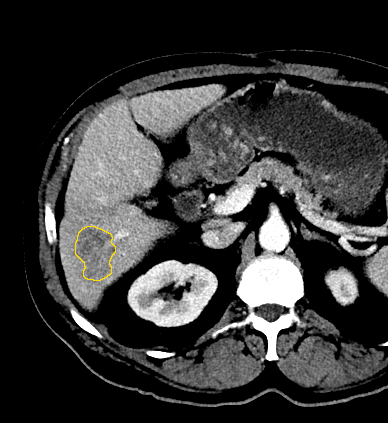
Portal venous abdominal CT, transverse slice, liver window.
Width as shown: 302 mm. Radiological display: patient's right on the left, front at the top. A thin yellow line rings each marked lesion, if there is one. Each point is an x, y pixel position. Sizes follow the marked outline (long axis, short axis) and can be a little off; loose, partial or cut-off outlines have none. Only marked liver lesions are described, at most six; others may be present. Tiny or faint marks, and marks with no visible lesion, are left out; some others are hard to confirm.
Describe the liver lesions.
Slightly hypoattenuating lesion in the right liver lobe, about 4.2 x 3.0 cm.
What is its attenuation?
Its attenuation is about 70 HU; the adjacent liver is about 85 HU.